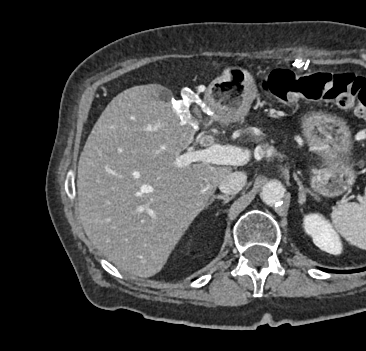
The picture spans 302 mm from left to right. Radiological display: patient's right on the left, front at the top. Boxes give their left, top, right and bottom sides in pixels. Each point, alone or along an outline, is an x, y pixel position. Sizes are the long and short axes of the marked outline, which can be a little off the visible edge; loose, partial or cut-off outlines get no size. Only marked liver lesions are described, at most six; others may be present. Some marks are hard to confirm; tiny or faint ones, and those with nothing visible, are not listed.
CT of the liver, axial slice, soft-tissue window.
FINDINGS: A hypoattenuating lesion is seen in the liver, abutting the liver capsule. It measures about 5 HU against about 70 HU in the liver around it. Its margin is well defined. It lies at (163, 95).
Conclusion: Hypoattenuating lesion in the liver on this slice.